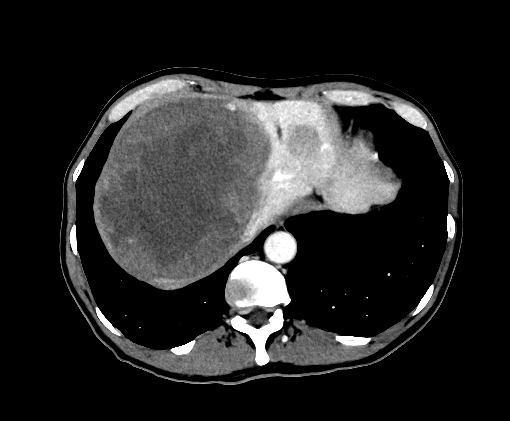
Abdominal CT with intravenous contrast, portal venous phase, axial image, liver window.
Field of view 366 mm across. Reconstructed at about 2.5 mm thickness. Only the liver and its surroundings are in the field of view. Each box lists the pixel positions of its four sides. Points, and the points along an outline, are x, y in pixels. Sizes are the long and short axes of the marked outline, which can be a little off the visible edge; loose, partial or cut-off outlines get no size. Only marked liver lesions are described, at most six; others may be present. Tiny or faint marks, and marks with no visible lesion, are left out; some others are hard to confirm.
- Findings: This slice shows at least two marked liver lesions. (1) Large hypoattenuating, poorly enhancing mass, in the liver, subcapsular, at (183, 184). (2) Round hypoattenuating focal lesion, 28 x 25 mm, in the left liver lobe, outline (297, 125) (307, 125) (317, 131) (321, 139) (321, 147) (316, 156) (302, 159) (292, 155) (289, 152) (287, 146) (287, 131) (290, 127).
- Appearance: Lesion 1 measures about 45 HU against about 100 HU in the liver around it.
- Impression: Multiple liver lesions in both lobes.